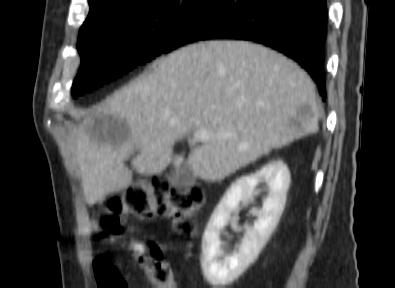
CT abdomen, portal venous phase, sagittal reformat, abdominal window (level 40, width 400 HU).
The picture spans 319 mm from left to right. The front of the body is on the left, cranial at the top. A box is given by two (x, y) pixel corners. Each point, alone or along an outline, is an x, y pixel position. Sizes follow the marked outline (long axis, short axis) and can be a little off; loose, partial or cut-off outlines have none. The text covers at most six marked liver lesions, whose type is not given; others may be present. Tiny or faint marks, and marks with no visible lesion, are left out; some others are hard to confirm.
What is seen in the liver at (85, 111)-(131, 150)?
Hypoattenuating focal lesion in the liver, about 3.8 x 3.2 cm. Its attenuation is about 20 HU; the adjacent liver is about 80 HU.
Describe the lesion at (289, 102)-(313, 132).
Lobulated hypoattenuating, poorly enhancing lesion in the right liver lobe, posteriorly, about 2.6 x 1.4 cm overall. It is hypoattenuating to the liver parenchyma by about 40 HU (40 versus 80 HU). It could be a cluster of lesions or two adjacent lesions that have merged.